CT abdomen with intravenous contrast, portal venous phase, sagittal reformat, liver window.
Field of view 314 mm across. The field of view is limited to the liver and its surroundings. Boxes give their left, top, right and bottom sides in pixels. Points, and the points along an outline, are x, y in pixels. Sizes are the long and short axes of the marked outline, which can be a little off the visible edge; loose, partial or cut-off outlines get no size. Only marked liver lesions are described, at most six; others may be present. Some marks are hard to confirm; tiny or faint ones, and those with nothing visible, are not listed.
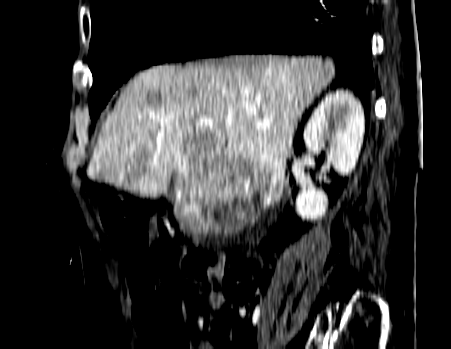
Description: At least three marked liver lesions are seen on this plane. (1) Large lobulated hypoattenuating lesion in the liver, at (225, 195). (2) Hypoattenuating focal lesion in the liver, at (139, 168). (3) Round hypoattenuating lesion, 12 x 11 mm, in the liver, outline (148, 90) (159, 90) (161, 93) (161, 100) (159, 100) (158, 103) (148, 103) (146, 100) (146, 93). Lesion 1's attenuation is about 85 HU; the adjacent liver is about 110 HU. It shows heterogeneous contrast enhancement, from about 45 to 115 HU. It may consist of adjoining lesions.
Conclusion: Multiple liver lesions. All are hypoattenuating to the liver.